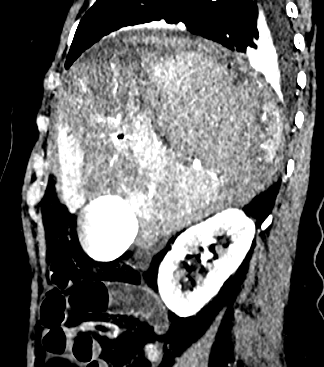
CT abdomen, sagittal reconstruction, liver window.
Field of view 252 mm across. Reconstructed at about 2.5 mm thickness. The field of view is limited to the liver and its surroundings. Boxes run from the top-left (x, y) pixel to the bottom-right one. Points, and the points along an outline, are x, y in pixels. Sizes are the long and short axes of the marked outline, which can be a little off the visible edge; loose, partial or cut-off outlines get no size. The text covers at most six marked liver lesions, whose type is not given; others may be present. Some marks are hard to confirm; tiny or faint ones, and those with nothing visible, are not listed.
Description: Two focal liver lesions are marked on this plane. (1) Large nearly isoattenuating mass, in the right lobe, at (206, 113). (2) Large lesion in the liver, at (109, 171). Lesion 1 measures about 75 HU against about 70 HU in the liver around it.
Impression: Multiple liver lesions.